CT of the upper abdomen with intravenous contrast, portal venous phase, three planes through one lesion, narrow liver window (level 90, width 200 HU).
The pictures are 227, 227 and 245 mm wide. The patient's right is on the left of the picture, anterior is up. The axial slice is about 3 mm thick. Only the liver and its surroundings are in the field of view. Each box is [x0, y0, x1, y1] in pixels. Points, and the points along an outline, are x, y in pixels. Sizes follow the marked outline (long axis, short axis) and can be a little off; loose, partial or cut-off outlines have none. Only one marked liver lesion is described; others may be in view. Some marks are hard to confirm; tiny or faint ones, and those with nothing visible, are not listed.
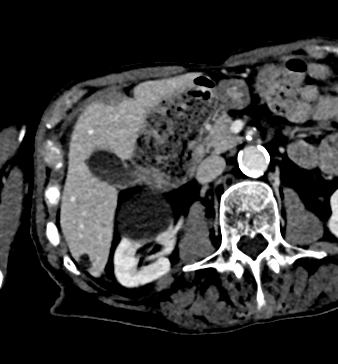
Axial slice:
There is an oval hypoattenuating lesion in the right lobe, anteriorly, measuring about 16 x 10 mm. Its attenuation is about 75 HU; the adjacent liver is about 110 HU. Its bounding box is [100, 91, 122, 105].
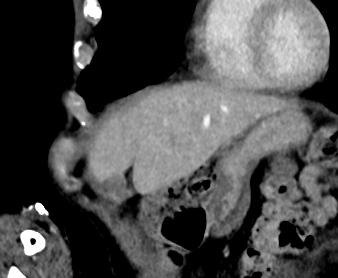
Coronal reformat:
Location on the image: (114, 184).
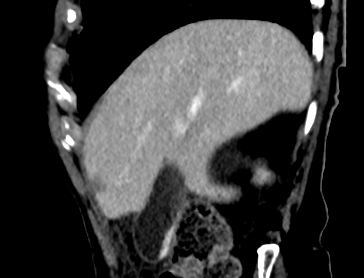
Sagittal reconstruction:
11 x 10 mm. Its bounding box is [91, 177, 105, 191].
Summary: Oval hypoattenuating lesion in the right lobe.